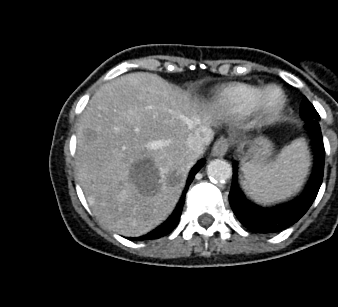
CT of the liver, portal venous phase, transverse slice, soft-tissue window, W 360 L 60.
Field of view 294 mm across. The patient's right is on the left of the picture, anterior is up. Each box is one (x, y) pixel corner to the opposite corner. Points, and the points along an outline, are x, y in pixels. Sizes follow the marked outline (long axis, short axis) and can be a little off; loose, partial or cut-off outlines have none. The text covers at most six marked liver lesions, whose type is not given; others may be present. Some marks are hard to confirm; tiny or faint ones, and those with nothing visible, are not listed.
{"findings": "Two focal liver lesions are marked on this slice. (1) Lobulated poorly enhancing, hypoattenuating mass mostly in the right hepatic lobe, 49 x 34 mm overall, outline 143,158 150,158 154,162 162,176 172,169 179,170 183,174 182,182 179,185 173,187 163,184 160,189 154,195 151,196 144,196 140,194 130,182 128,175 131,165 134,162. (2) Round hypoattenuating lesion in the right hepatic lobe, at (89, 135). This slice passes near its upper end.", "appearance": "Lesion 1's attenuation is about 40 HU; the adjacent liver is about 90 HU. It may consist of adjoining lesions.", "impression": "Multiple liver lesions in the right lobe, up to 4.9 cm here."}